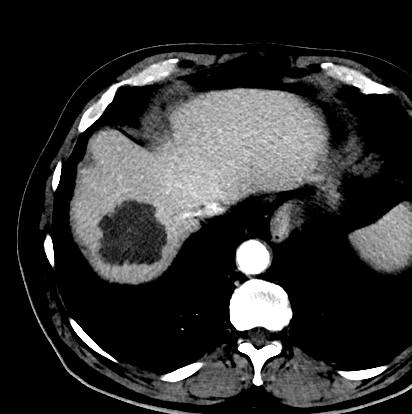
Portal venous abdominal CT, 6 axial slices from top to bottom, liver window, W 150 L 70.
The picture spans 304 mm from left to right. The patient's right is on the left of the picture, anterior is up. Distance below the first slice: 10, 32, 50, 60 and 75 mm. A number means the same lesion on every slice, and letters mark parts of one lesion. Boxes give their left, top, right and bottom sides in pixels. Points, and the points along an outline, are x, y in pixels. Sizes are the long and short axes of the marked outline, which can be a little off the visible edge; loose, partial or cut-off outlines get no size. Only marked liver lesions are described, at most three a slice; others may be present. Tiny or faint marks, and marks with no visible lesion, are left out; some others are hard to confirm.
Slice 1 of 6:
(1) This slice shows a round hypoattenuating lesion in the right lobe, about 5.5 x 5.2 cm. It measures about 20 HU against about 85 HU in the liver around it. Its margin is well defined. Location on the image: left=98, top=200, right=166, bottom=265.
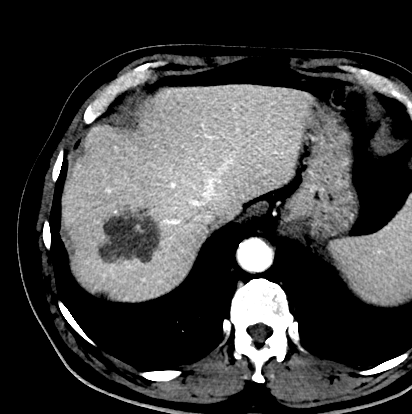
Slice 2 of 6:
(1) Hypoattenuating, poorly enhancing lesion in the right lobe, about 5.0 x 4.5 cm. Its attenuation is about 35 HU; the adjacent liver is about 95 HU. Position: left=98, top=209, right=160, bottom=262.
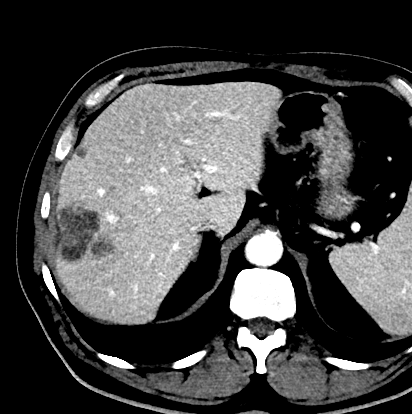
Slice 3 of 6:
Two focal liver lesions are marked on this slice. (2) Hypoattenuating, poorly enhancing lesion, in the right liver lobe, at (75, 230). (3) Hypoattenuating focal lesion, 0.8 cm, in the right hepatic lobe, anteriorly, within left=77, top=148, right=85, bottom=157. Lesion 3 is too small to characterize. Lesion 2 measures about 45 HU against about 95 HU in the liver around it.
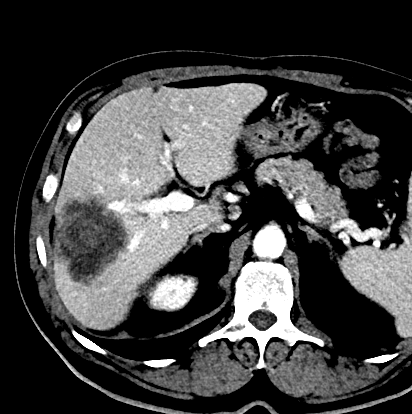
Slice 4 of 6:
This slice shows two marked liver lesions. (2) 6.4 x 5.6 cm rounded hypoattenuating, poorly enhancing lesion in the right lobe, within left=54, top=197, right=128, bottom=283. (4) 0.4 cm hypoattenuating lesion in the liver, within left=153, top=88, right=157, bottom=91. At this size, lesion 4 is too small to characterize. Lesion 2 is hypoattenuating to the liver parenchyma by about 65 HU (35 versus 100 HU).
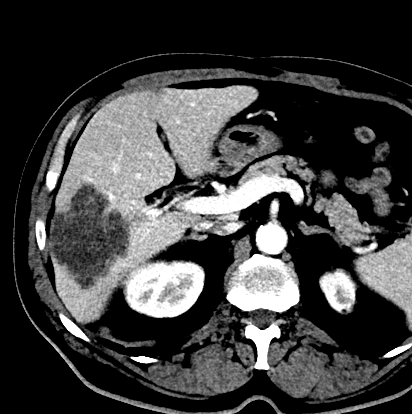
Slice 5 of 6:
(2) This slice shows a poorly enhancing, hypoattenuating lesion in the right liver lobe, about 7.8 x 5.9 cm. Its attenuation is about 35 HU; the adjacent liver is about 100 HU. Its bounding box is left=49, top=184, right=129, bottom=288.
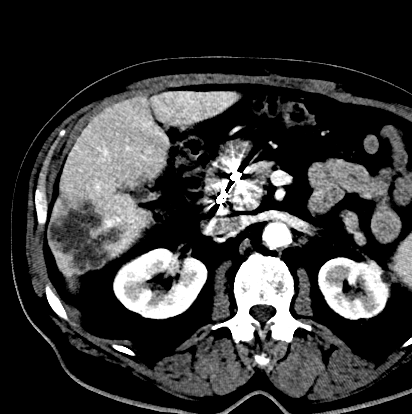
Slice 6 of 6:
(2) There is a hypoattenuating lesion in the right liver lobe, subcapsular, measuring about 5.6 x 5.3 cm. It is hypoattenuating to the liver parenchyma by about 65 HU (35 versus 100 HU). It enhances only in part, measuring from about 20 to 80 HU. Position: left=49, top=198, right=123, bottom=271.
Conclusion: The scan holds four marked liver lesions.